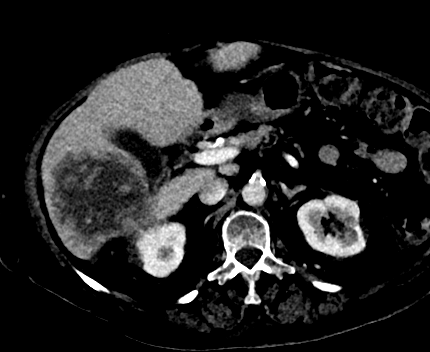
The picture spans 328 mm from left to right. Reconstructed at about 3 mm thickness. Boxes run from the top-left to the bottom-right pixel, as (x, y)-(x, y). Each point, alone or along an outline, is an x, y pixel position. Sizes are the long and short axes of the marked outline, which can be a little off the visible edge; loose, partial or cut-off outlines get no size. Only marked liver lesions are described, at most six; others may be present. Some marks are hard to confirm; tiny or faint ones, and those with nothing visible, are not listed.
Liver CT, portal venous phase, axial image, narrow liver window (level 100, width 180 HU).
FINDINGS: Large round hypoattenuating lesion in the right lobe. This slice passes near its lower end. It is hypoattenuating to the liver parenchyma by about 55 HU (50 versus 105 HU). It is partially enhancing, ranging from about 30 to 80 HU. Position: (100, 196).
Conclusion: Large round hypoattenuating lesion in the right lobe on this slice.